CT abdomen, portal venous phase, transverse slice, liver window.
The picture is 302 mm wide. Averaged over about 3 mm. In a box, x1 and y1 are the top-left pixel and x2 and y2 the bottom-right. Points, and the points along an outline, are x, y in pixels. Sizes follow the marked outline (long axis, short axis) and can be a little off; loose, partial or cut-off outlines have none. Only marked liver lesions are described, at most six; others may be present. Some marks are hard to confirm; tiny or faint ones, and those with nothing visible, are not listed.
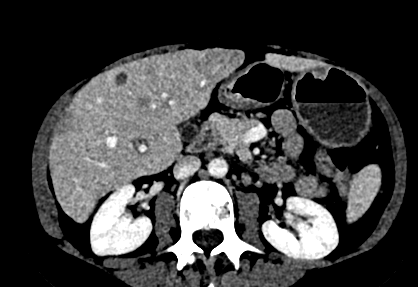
{"findings": "At least two marked liver lesions are seen on this slice. (1) 1.0 x 0.9 cm rounded hypoattenuating, poorly enhancing focal lesion in the liver, within x1=115 y1=72 x2=126 y2=84. (2) Hypoattenuating lesion, in the liver, at (142, 101).", "appearance": "Lesion 1 is hypoattenuating to the liver parenchyma by about 45 HU (55 versus 100 HU).", "impression": "Multiple liver lesions, up to 1.0 cm here."}